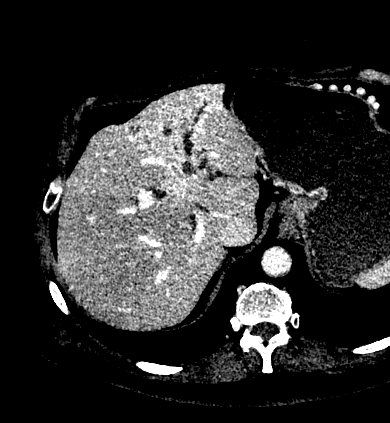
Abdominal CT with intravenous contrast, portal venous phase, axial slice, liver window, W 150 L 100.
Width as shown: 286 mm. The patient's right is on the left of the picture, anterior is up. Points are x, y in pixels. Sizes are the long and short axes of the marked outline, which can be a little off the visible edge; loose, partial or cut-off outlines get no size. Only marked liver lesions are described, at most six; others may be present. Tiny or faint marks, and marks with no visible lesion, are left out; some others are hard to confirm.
This slice shows a hypoattenuating lesion in the liver, about 5 mm. It is too small to characterize. It lies at (167, 131).